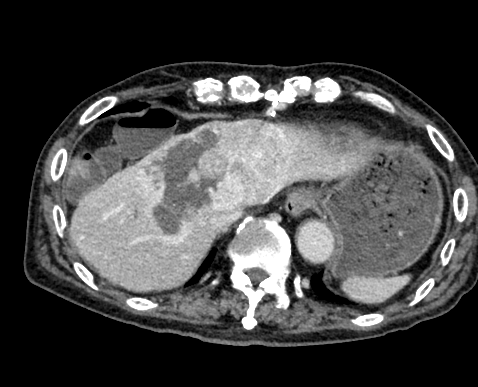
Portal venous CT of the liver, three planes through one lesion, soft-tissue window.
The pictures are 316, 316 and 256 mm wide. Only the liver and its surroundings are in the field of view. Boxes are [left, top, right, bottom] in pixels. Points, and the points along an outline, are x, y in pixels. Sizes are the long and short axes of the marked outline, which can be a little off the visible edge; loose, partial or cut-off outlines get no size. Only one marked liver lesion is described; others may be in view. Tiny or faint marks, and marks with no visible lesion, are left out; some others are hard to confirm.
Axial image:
This slice shows a large lobulated lesion with heterogeneous enhancement in the liver. It enhances only in part, measuring from about 25 to 175 HU. Its outline is notched, as when neighboring lesions touch. Position: (244, 163).
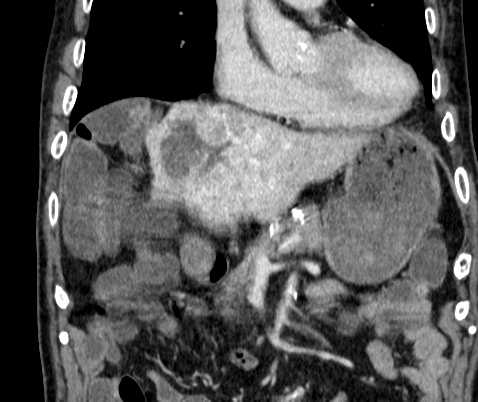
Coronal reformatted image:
Position: (218, 150).
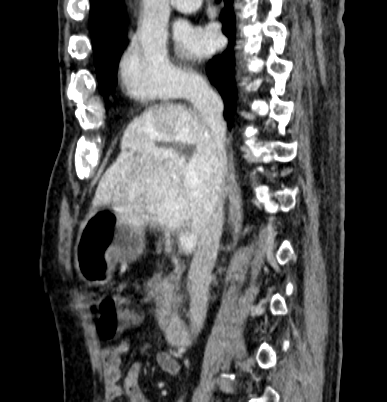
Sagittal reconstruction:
Location on the image: (165, 158).
Impression: Large lobulated lesion with heterogeneous enhancement in the liver.